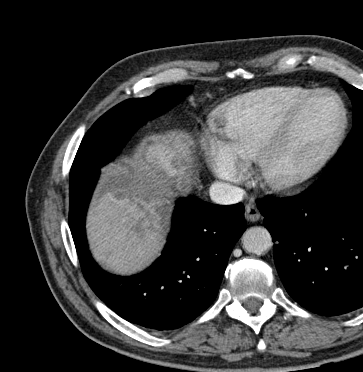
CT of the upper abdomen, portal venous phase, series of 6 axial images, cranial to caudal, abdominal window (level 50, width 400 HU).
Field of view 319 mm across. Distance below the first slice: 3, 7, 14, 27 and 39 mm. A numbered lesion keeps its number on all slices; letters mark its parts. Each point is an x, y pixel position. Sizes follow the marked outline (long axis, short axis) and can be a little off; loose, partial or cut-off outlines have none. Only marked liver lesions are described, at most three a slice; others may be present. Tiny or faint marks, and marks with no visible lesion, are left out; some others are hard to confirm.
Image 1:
There are five marked areas on this slice; they are parts of three liver lesions. (1a) Hypoattenuating, poorly enhancing part, in the right lobe, at (146, 182). (1b) Faintly hypoattenuating part in the liver, at (178, 161). (1c) Hypoattenuating part in the liver, subcapsular, at (186, 182). Part 1a's attenuation is about 45 HU; the adjacent liver is about 85 HU.
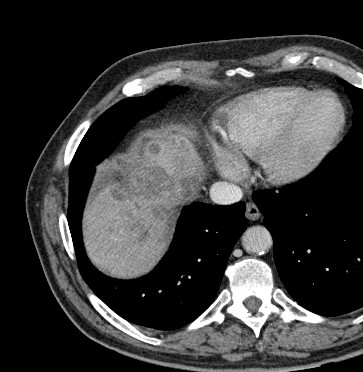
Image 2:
Four focal liver lesions are marked on this slice. (1) Large hypoattenuating, poorly enhancing lesion, mostly in the right hepatic lobe, at (137, 179). (2) 14 by 12 mm round hypoattenuating focal lesion in the right hepatic lobe, at (160, 211). (3) Hypoattenuating, poorly enhancing focal lesion in the right lobe, at (142, 234). Lesion 1's attenuation is about 45 HU; the adjacent liver is about 80 HU. Its outline is notched, as when neighboring lesions touch.
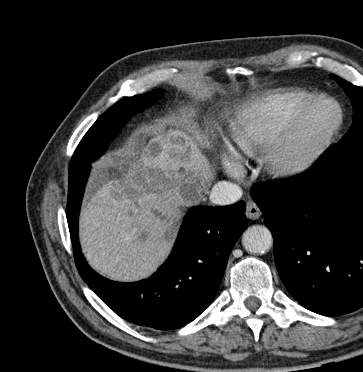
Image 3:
Four focal liver lesions are marked on this slice. (1) Large hypoattenuating mass lesion, mainly in the right lobe, at (137, 179). (3) 11 by 9 mm hypoattenuating lesion in the right liver lobe, at (143, 235). (2) Hypoattenuating lesion, in the right lobe, at (161, 213). Lesion 1 measures about 50 HU against about 85 HU in the liver around it. It enhances only in part, measuring from about 15 to 80 HU.
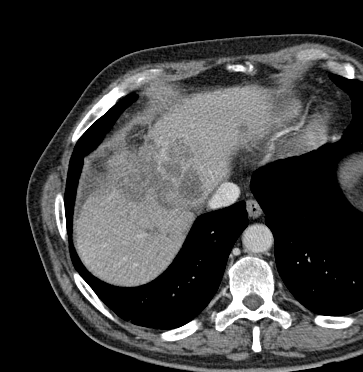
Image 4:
This slice shows two marked liver lesions. (1) Large lobulated hypoattenuating lesion, mostly in the right hepatic lobe, at (133, 173). (4) Hypoattenuating, poorly enhancing focal lesion in the right liver lobe, at (155, 231). Lesion 1 is hypoattenuating to the liver parenchyma by about 35 HU (50 versus 85 HU). It is partially enhancing, ranging from about 5 to 80 HU.
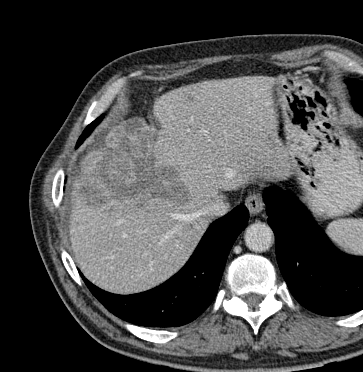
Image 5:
This slice shows two marked liver lesions. (1) Large lobulated poorly enhancing, hypoattenuating lesion mostly in the right hepatic lobe, at (129, 172). (5) Hypoattenuating lesion in the left hepatic lobe, at (189, 97). It is larger on the slices below. Lesion 1 measures about 55 HU against about 90 HU in the liver around it. It may consist of adjoining lesions.
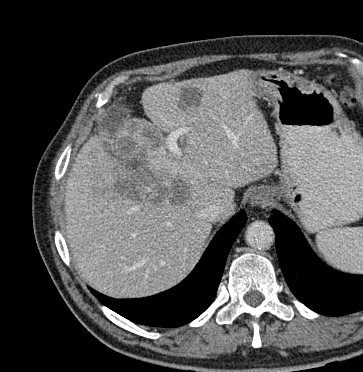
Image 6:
Two focal liver lesions are marked on this slice. (1) Large poorly enhancing, hypoattenuating lesion mostly in the right hepatic lobe, at (133, 179). (5) 25 by 22 mm hypoattenuating lesion mostly in the left hepatic lobe, at (189, 96). Lesion 1 measures about 50 HU against about 90 HU in the liver around it. It could be a cluster of lesions or two adjacent lesions that have merged.
Impression: These slices show six marked liver lesions in both lobes.